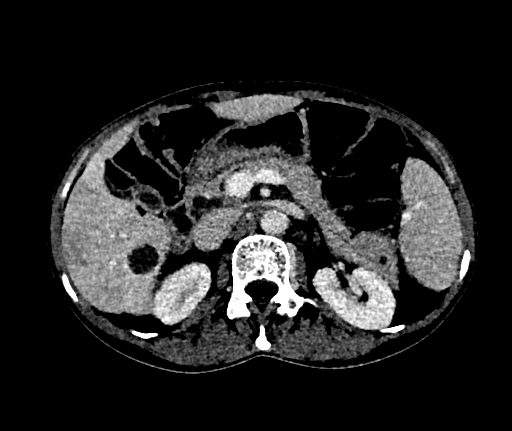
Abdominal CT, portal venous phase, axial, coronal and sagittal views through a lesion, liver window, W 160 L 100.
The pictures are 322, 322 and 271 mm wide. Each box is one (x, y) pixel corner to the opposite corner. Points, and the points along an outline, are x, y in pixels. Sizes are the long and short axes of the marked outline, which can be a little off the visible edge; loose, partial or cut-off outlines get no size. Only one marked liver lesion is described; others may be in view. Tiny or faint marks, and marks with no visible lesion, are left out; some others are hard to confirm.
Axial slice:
This slice shows a hypoattenuating lesion in the right liver lobe, about 20 by 18 mm. It is hypoattenuating to the liver parenchyma by about 90 HU (25 versus 115 HU). It is well defined. Its bounding box is (129, 244) to (157, 273).
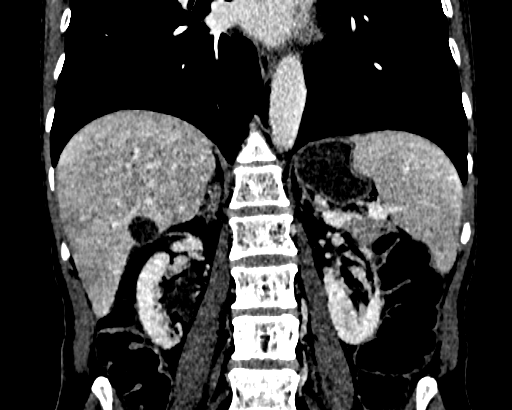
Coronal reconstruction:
19 by 17 mm. Position: (129, 216) to (157, 242).
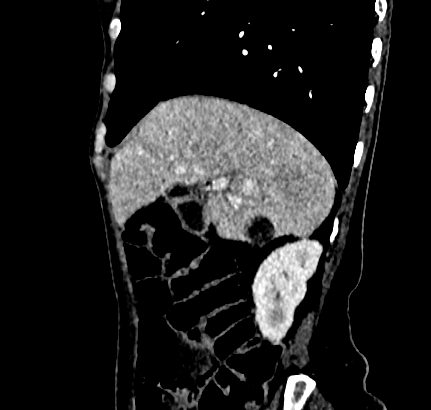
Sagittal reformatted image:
18 by 17 mm. Its bounding box is (246, 216) to (273, 242).
Summary: The lesion spans 18 mm transverse, 19 mm anteroposterior and 17 mm craniocaudal, volume about 3 mL.